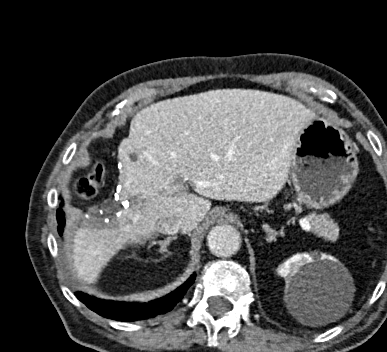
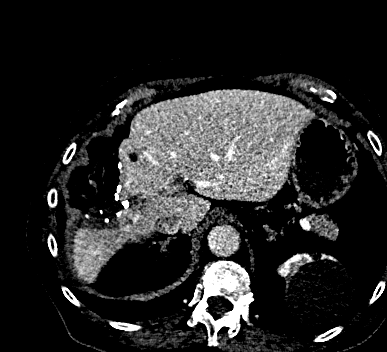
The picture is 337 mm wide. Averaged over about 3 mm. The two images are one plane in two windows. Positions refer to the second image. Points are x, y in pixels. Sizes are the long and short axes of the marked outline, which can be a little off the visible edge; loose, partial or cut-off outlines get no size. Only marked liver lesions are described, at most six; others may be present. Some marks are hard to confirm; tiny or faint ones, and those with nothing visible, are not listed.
Portal venous CT of the liver, axial image, shown in an abdominal window and a narrow liver window.
FINDINGS: There is a hypoattenuating lesion in the liver, measuring about 8 mm. At this size it is too small to characterize. Location on the image: (133, 157).
IMPRESSION: Hypoattenuating lesion, 8 mm, in the liver.